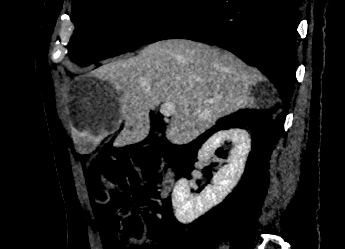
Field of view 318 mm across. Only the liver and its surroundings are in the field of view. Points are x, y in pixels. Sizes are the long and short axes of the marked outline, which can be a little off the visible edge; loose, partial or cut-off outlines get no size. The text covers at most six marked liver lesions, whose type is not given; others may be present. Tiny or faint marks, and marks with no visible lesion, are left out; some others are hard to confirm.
CT of the liver with intravenous contrast, portal venous phase, sagittal reformatted image, liver window, W 200 L 100.
On this image: This plane shows at least two marked liver lesions. (1) 70 by 54 mm poorly enhancing, hypoattenuating mass in the liver, at (93, 106). (2) 26 by 25 mm poorly enhancing, hypoattenuating lesion in the right hepatic lobe, toward the back, at (263, 94). Lesion 1 measures about 45 HU against about 95 HU in the liver around it.
Summary: Multiple liver lesions, up to 7.0 cm here.